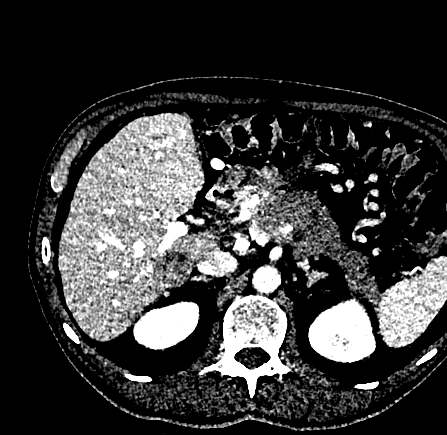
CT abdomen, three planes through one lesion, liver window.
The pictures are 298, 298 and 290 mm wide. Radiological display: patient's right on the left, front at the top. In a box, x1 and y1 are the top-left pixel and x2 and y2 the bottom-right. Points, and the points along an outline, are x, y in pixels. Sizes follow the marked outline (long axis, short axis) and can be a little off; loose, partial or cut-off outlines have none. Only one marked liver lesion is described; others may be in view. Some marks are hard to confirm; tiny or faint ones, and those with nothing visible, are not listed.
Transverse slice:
There is a hypoattenuating focal lesion in the right lobe, subcapsular, measuring about 25 x 24 mm. It is hypoattenuating to the liver parenchyma by about 45 HU (90 versus 135 HU). Its attenuation is heterogeneous, from about 40 to 135 HU. Its outline runs through 172,248 177,248 184,251 190,260 189,272 186,278 179,284 168,283 160,277 155,270 155,266 161,256 167,250.
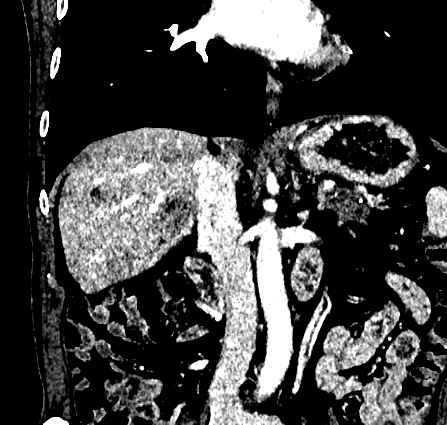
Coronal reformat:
27 x 23 mm. Outline: 172,197 179,197 187,201 190,206 191,214 187,226 180,232 163,233 158,229 156,215 161,204 167,198.
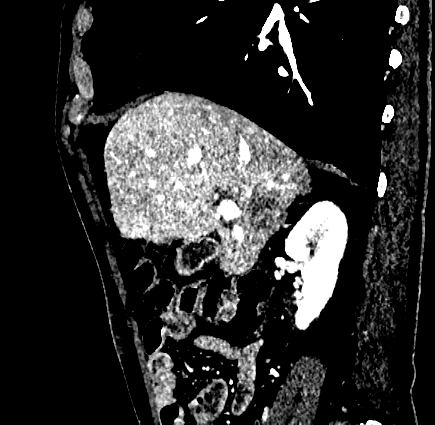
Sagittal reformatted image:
26 x 24 mm. Outline: 260,197 268,197 277,201 283,206 285,212 280,226 268,233 259,232 258,230 253,229 248,220 248,209 250,204 252,201.
Summary: The lesion has a longest axial diameter of 25 mm over all slices, spans 32 mm from top to bottom and holds about 7.5 mL.